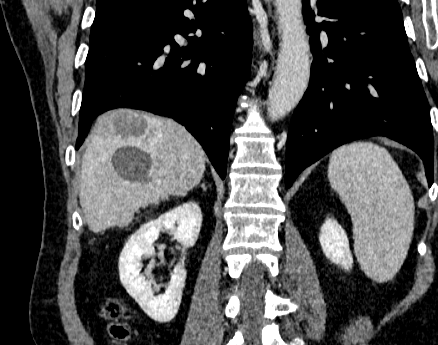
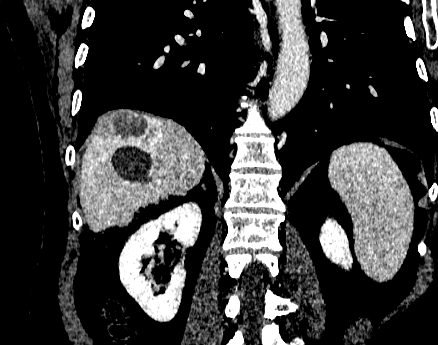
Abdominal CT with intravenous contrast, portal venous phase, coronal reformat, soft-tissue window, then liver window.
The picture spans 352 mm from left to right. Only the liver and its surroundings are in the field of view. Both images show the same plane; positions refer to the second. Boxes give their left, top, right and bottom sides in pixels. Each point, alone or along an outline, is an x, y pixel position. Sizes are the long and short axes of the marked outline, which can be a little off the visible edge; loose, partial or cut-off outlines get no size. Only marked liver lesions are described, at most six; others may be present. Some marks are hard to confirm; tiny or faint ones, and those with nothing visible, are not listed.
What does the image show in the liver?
Two focal liver lesions are marked on this plane. (1) Hypoattenuating lesion, 37 x 29 mm, in the right liver lobe, outline (123, 146) (135, 146) (142, 149) (148, 154) (150, 157) (151, 165) (148, 173) (149, 180) (147, 182) (127, 180) (126, 178) (121, 177) (115, 170) (112, 163) (112, 156) (117, 148). (2) Hypoattenuating mass, in the right hepatic lobe, at (125, 124).
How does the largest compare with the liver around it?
Lesion 1 measures about 25 HU against about 115 HU in the liver around it. Its margin is well defined.